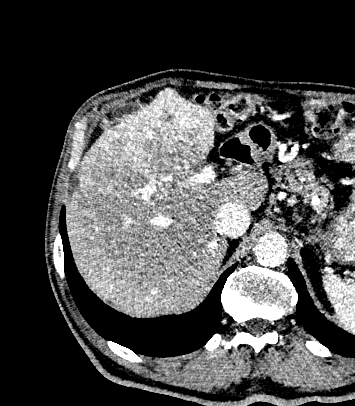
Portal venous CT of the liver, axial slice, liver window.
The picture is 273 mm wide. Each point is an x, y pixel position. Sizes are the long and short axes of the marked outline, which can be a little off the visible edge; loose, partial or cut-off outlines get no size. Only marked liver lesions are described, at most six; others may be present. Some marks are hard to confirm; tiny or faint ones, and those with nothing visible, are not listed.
{"findings": "Lesion in the liver, about 0.9 x 0.7 cm.", "position": "It lies at (167, 118).", "impression": "Lesion in the liver, 9 mm on this slice."}